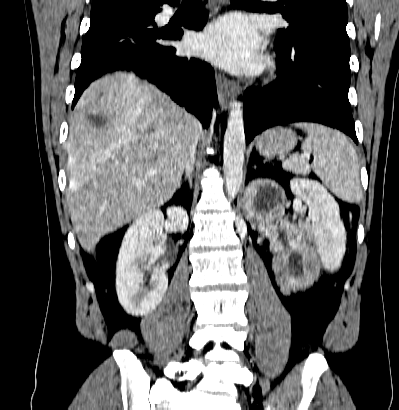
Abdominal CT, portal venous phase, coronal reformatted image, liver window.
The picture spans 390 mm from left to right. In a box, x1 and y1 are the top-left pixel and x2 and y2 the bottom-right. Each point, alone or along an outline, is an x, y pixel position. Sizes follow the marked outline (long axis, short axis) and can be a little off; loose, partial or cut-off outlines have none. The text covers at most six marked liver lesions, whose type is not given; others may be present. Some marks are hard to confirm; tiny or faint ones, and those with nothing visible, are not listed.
On this image: There is a large heterogeneously enhancing mass in the right lobe, subcapsular. It lies at (102, 123).
IMPRESSION: Large heterogeneously enhancing mass in the right lobe.